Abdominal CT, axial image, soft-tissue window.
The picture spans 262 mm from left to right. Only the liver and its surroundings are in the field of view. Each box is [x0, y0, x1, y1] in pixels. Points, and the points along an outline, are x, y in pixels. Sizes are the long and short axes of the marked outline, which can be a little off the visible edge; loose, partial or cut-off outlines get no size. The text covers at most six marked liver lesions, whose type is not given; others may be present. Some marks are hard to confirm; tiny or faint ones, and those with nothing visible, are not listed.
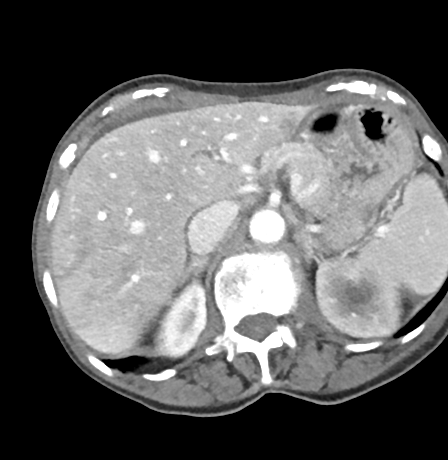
There is a hypoattenuating lesion in the left liver lobe. This slice passes near its lower end. It measures about 90 HU against about 140 HU in the liver around it. Position: (291, 126).